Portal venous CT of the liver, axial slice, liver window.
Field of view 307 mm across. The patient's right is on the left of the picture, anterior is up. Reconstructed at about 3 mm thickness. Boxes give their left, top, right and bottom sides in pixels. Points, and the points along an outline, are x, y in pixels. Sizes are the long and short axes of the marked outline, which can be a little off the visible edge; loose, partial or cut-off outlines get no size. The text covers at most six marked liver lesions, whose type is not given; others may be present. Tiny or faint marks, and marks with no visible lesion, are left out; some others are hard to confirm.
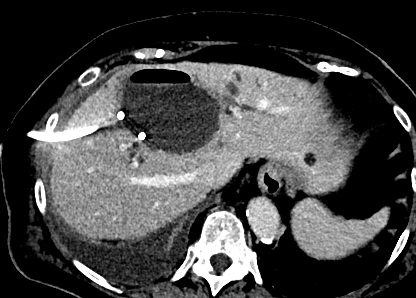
{"findings": "This slice shows three marked liver lesions. (1) 76 x 59 mm hypoattenuating lesion in the liver, outline (142, 68) (157, 68) (183, 72) (202, 93) (211, 96) (215, 100) (217, 104) (217, 126) (213, 135) (206, 142) (184, 151) (167, 151) (150, 146) (140, 135) (132, 132) (126, 126) (122, 119) (124, 85) (126, 80) (134, 72). (2) Hypoattenuating focal lesion, 8 mm, in the left lobe, outline (308, 153) (311, 153) (314, 156) (314, 161) (312, 163) (308, 163) (305, 160) (305, 155). (3) Hypoattenuating lesion, in the left lobe, at (232, 88). This slice passes near its lower end. Lesion 2 is too small to characterize.", "appearance": "Lesion 1's attenuation is about 15 HU; the adjacent liver is about 85 HU. Its attenuation is heterogeneous. It is well defined. It contains markedly hyperattenuating material (over 1000 HU) at (142, 134).", "impression": "Three liver lesions, the largest 7.6 cm on this slice. All are hypoattenuating to the liver."}